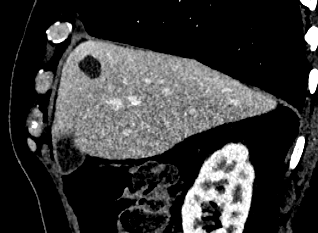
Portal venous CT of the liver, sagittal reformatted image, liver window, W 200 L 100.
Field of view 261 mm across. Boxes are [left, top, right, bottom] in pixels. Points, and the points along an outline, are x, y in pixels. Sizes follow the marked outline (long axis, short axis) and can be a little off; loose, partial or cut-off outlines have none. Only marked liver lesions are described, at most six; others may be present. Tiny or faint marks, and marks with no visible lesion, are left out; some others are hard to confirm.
There is an ovoid hypoattenuating lesion in the liver, measuring about 20 by 16 mm. Its attenuation is about 20 HU; the adjacent liver is about 125 HU. It is well defined. Outline: 88,55 92,56 94,59 99,62 100,73 98,77 90,77 86,75 79,66 79,62.